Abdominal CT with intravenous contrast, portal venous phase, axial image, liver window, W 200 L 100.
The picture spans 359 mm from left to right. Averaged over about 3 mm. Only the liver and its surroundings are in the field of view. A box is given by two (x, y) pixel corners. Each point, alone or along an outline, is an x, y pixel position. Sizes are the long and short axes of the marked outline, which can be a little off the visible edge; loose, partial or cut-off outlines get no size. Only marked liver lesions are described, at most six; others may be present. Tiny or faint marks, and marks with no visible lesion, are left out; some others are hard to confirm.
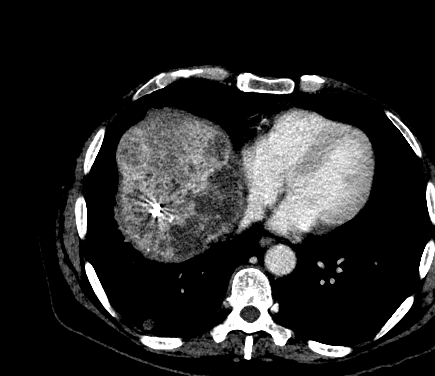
Description: This slice shows two marked areas that join into one lesion outside it. (1a) Large lobulated hypoattenuating part in the liver, subcapsular, at (168, 212). (1b) 23 x 16 mm ovoid slightly hypoattenuating part in the right lobe, within (122, 137)-(141, 163). Part 1a's attenuation is about 75 HU; the adjacent liver is about 110 HU. Its attenuation is heterogeneous, from about 35 to 130 HU. It may consist of adjoining lesions. It contains markedly hyperattenuating material (over 1000 HU) at (156, 207).